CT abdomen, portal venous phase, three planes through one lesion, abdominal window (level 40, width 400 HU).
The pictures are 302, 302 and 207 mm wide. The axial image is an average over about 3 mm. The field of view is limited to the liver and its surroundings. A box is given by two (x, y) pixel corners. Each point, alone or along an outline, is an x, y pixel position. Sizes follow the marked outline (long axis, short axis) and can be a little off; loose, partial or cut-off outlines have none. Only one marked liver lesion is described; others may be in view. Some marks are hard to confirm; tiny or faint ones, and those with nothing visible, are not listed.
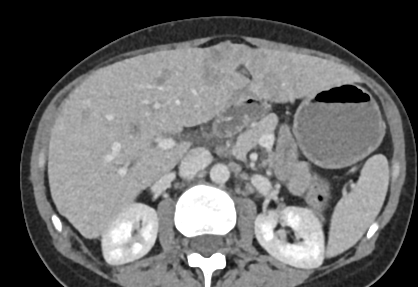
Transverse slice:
There is an oval slightly hypoattenuating lesion in the left hepatic lobe, measuring about 17 x 12 mm. It measures about 80 HU against about 95 HU in the liver around it. Its edge follows (268, 74) (275, 75) (279, 81) (279, 88) (275, 96) (271, 96) (267, 92) (263, 84) (263, 79).
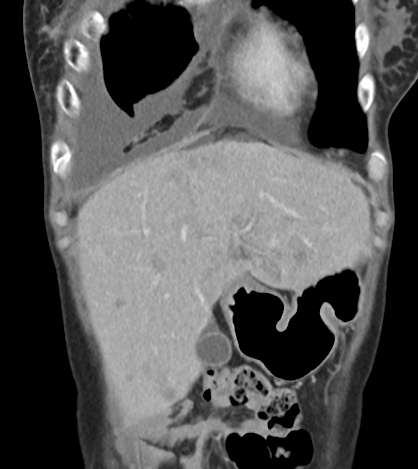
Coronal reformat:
17 x 12 mm. Its outline runs through (268, 260) (274, 262) (279, 268) (280, 279) (277, 281) (268, 279) (263, 270) (263, 264).
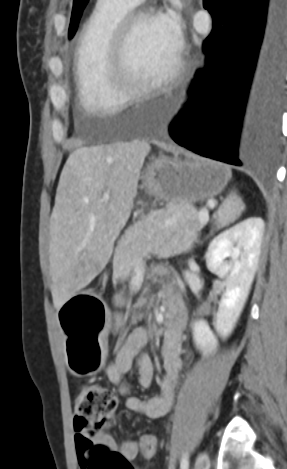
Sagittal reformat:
20 x 13 mm. Its outline runs through (86, 260) (91, 260) (92, 262) (97, 263) (98, 267) (95, 272) (91, 274) (87, 279) (79, 281) (74, 277) (74, 270) (79, 263) (85, 262).
Conclusion: The lesion spans 13 mm transverse, 19 mm anteroposterior and 16 mm craniocaudal, volume about 1.7 mL.